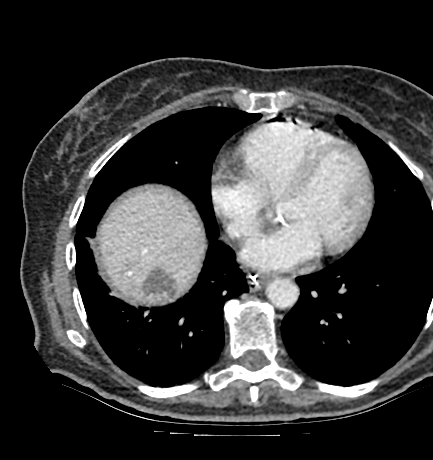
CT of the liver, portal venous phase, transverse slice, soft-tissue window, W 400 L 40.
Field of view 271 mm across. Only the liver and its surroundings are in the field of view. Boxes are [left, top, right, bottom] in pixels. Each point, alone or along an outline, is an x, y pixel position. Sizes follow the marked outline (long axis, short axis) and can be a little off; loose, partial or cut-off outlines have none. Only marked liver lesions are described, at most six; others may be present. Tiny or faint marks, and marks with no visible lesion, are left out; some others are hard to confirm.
Findings: This slice shows a round hypoattenuating focal lesion in the right hepatic lobe, about 21 x 18 mm. It measures about 35 HU against about 125 HU in the liver around it. It is well defined. Location on the image: [143, 268, 175, 296].
IMPRESSION: Round hypoattenuating focal lesion in the right hepatic lobe, 2.1 cm on this slice.